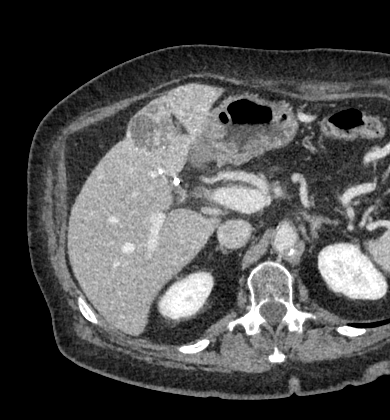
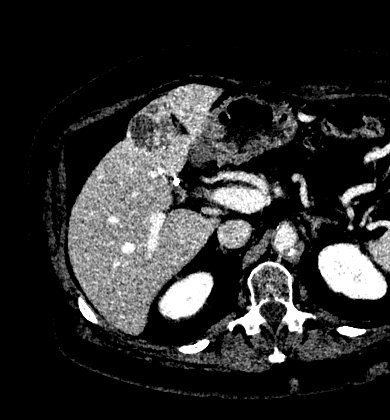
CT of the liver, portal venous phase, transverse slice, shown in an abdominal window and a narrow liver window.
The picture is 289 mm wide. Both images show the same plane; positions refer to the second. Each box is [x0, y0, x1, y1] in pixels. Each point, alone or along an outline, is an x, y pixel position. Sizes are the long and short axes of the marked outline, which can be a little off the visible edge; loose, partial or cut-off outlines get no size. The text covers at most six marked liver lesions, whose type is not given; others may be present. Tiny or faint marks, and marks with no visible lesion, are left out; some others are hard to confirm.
{"findings": "This slice shows two marked liver lesions. (1) Hypoattenuating lesion mostly in the right hepatic lobe, subcapsular, at (145, 132). (2) Hypoattenuating lesion in the liver, at (152, 109).", "appearance": "Lesion 1's attenuation is about 50 HU; the adjacent liver is about 115 HU. It is partially enhancing, ranging from about 30 to 115 HU.", "impression": "Multiple liver lesions."}